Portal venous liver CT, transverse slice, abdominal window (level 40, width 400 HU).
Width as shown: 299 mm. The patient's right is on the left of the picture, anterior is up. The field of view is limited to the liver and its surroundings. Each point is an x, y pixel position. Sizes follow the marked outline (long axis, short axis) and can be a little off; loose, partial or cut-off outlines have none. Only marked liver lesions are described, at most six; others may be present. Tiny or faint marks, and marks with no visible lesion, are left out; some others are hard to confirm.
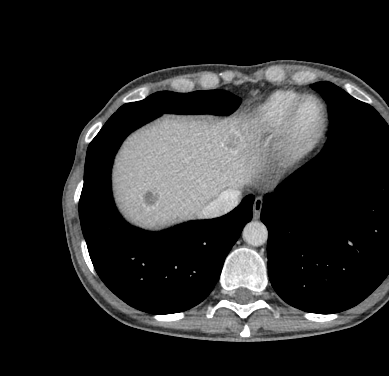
This slice shows two marked liver lesions. (1) Rounded hypoattenuating, poorly enhancing focal lesion, 12 x 11 mm, in the right hepatic lobe, at (150, 198). (2) Hypoattenuating lesion, in the left hepatic lobe, at (234, 141). Lesion 1 measures about 45 HU against about 110 HU in the liver around it. It is well circumscribed.